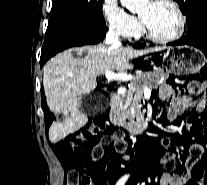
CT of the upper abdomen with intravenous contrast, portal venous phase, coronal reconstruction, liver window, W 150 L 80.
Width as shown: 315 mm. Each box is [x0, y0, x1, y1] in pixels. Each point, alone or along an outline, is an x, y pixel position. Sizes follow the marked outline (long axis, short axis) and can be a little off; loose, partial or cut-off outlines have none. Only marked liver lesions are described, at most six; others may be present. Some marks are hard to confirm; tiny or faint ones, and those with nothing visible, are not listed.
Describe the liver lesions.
There are at least three marked areas on this plane; they are parts of at least two liver lesions. (1) Hypoattenuating lesion, 26 x 20 mm, in the right hepatic lobe, subcapsular, within [71, 46, 87, 58]. (2a) Hypoattenuating, poorly enhancing part, 16 x 14 mm, in the right hepatic lobe, within [57, 113, 65, 121]. (2b) Hypoattenuating part, in the right liver lobe, at (68, 115).
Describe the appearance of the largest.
Lesion 1 measures about 80 HU against about 105 HU in the liver around it.